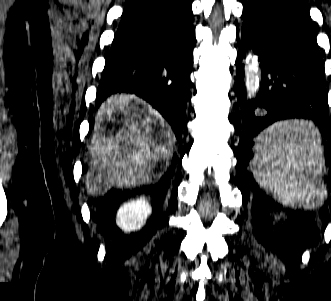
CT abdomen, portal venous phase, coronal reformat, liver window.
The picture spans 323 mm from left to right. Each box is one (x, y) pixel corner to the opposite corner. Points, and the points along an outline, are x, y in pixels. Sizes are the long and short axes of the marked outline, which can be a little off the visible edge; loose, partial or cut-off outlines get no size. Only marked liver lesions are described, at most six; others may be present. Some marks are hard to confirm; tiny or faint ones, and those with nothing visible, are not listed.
This plane shows three marked areas that join into one lesion outside it. (1a) Large hypoattenuating part in the right liver lobe, at (120, 125). (1b) Hypoattenuating part, 24 by 14 mm, in the right liver lobe, subcapsular, within (148, 158) to (166, 179). (1c) Mildly hypoattenuating part, in the right lobe, at (101, 177). Part 1a's attenuation is about 40 HU; the adjacent liver is about 75 HU. It is partially enhancing, ranging from about 5 to 75 HU. It may consist of adjoining lesions.